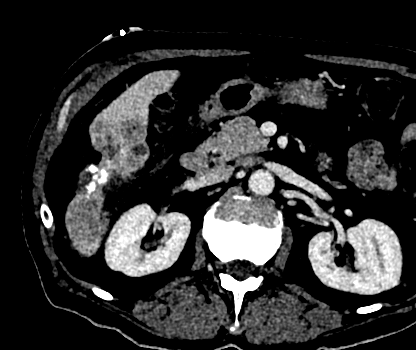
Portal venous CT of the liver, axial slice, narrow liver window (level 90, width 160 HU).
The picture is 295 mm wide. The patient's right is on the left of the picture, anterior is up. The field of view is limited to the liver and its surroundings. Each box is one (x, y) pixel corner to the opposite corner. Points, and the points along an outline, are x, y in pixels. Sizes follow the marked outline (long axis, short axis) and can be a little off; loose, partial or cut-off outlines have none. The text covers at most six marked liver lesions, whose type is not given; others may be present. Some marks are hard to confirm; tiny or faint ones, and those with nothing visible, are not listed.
FINDINGS: Large lesion in the right hepatic lobe. It enhances unevenly, from about 45 to 110 HU. It could be a cluster of lesions or two adjacent lesions that have merged. Position: (123, 150).
IMPRESSION: Large lesion in the right hepatic lobe on this slice.